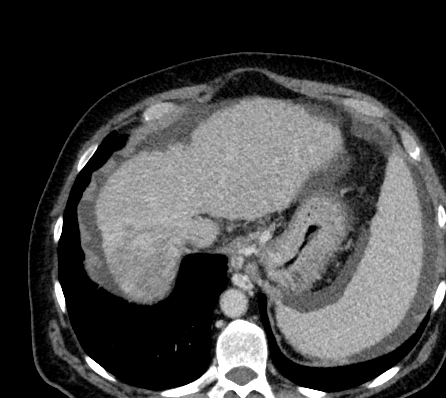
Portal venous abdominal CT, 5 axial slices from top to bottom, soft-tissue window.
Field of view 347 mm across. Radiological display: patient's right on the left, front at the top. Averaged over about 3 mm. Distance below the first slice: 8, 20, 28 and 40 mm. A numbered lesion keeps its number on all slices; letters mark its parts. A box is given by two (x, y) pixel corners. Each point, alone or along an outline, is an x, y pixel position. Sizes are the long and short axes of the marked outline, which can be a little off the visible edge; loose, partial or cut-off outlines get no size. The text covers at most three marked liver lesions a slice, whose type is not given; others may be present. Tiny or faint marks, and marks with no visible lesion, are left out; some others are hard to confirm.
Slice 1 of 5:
(1) A round hypoattenuating lesion is seen mostly in the right hepatic lobe; it measures about 56 x 49 mm on this slice. It measures about 85 HU against about 110 HU in the liver around it. It lies within (109, 226)-(171, 290).
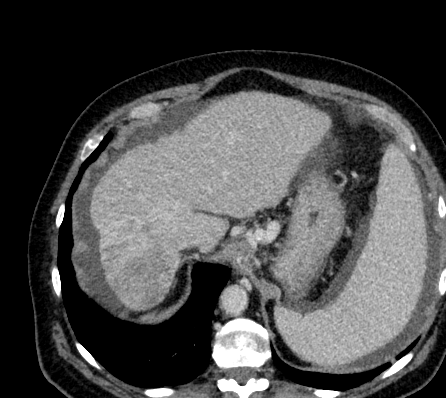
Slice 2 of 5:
(1) There is a large hypoattenuating mass mainly in the right lobe. It measures about 90 HU against about 115 HU in the liver around it. Position: (141, 270).
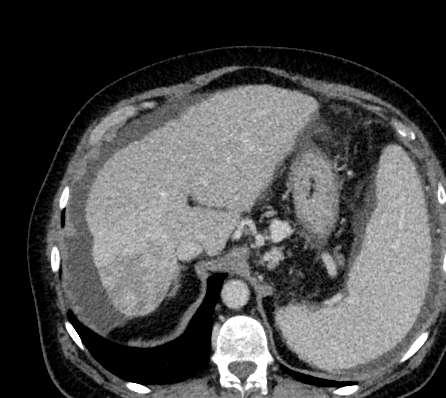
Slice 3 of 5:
(1) A hypoattenuating mass lesion is seen in the right hepatic lobe, posteriorly; it measures about 58 x 51 mm on this slice. It measures about 95 HU against about 120 HU in the liver around it. It lies within (102, 240)-(169, 310).
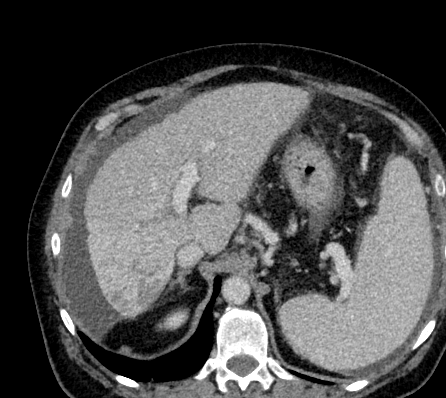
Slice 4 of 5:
(1) Mass lesion with heterogeneous contrast enhancement in the right liver lobe, posteriorly. It ranges from about 70 to 135 HU. It lies at (130, 288).
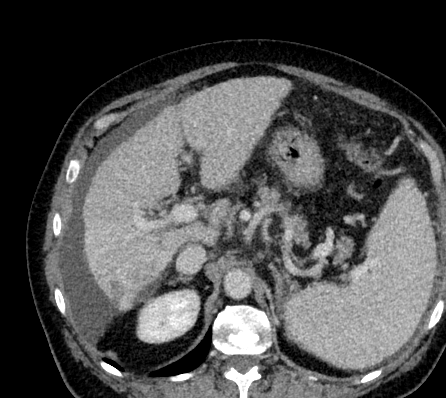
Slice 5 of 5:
(1) This slice shows a faintly hypoattenuating focal lesion in the right hepatic lobe, toward the back. It is larger on the slices above. It measures about 90 HU against about 105 HU in the liver around it. It enhances unevenly, from about 60 to 125 HU. Location on the image: (124, 296).
Impression: These slices show one marked liver lesion in the right lobe.